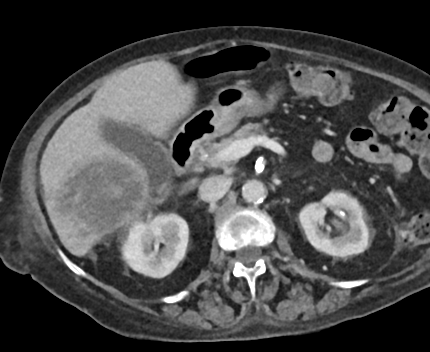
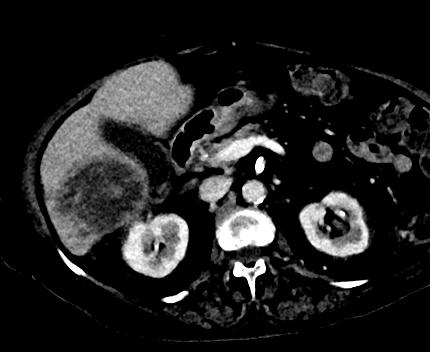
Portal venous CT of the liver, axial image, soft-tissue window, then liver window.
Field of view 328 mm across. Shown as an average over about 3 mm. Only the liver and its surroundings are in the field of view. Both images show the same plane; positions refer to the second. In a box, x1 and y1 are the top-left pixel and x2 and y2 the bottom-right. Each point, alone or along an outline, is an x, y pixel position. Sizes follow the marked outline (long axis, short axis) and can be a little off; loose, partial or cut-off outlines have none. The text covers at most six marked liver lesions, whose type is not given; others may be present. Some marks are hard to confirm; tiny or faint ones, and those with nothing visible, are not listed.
Description: A large hypoattenuating lesion is seen in the right lobe. It is larger on the slices above. It is hypoattenuating to the liver parenchyma by about 60 HU (45 versus 105 HU). It enhances only in part, measuring from about 30 to 80 HU. Location on the image: (98, 194).
Impression: Large hypoattenuating lesion in the right lobe on this slice.